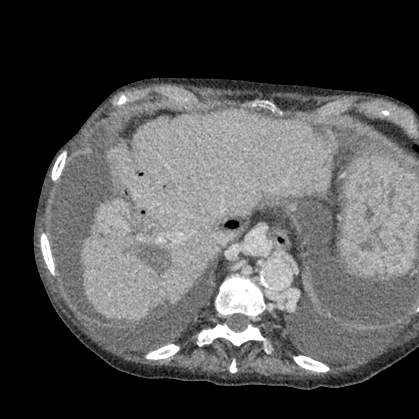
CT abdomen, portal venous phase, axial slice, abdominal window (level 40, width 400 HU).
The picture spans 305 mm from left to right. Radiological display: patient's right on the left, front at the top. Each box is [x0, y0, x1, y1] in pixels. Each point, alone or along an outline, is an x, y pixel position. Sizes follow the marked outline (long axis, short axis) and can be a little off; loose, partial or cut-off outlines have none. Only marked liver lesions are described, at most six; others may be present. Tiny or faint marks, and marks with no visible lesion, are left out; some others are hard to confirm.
On this image: Oval hypoattenuating focal lesion in the right lobe, about 27 by 20 mm. It measures about 40 HU against about 100 HU in the liver around it. It is well defined. Its edge follows 146,243 158,244 169,249 172,265 164,273 160,275 156,274 139,258 139,249.
Impression: Oval hypoattenuating focal lesion, 2.7 cm, in the right lobe.